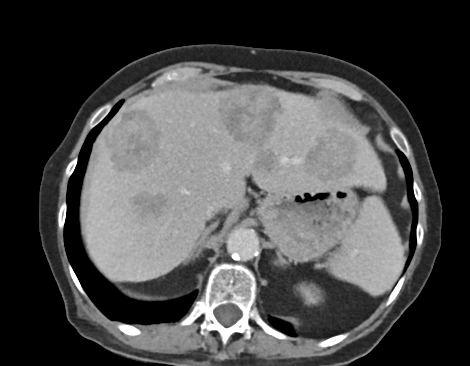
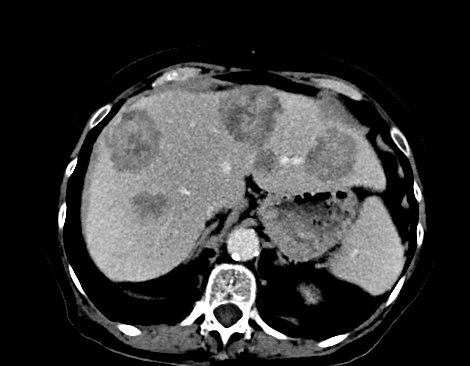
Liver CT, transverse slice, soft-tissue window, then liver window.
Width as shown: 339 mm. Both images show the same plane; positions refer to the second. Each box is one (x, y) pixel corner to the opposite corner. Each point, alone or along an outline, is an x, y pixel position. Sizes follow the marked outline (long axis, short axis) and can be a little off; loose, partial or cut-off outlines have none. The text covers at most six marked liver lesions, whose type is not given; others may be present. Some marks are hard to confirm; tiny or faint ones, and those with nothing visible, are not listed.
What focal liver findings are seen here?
There are five marked areas on this slice; they are parts of four liver lesions. (1) Hypoattenuating mass in the left liver lobe, 6.5 x 4.4 cm overall, within (218, 86) to (281, 173). (2) 4.7 x 4.0 cm rounded hypoattenuating lesion in the liver, within (104, 111) to (160, 171). (3a) 4.3 x 3.6 cm rounded hypoattenuating part in the left lobe, within (305, 127) to (357, 185). (4) 2.8 x 2.1 cm ovoid hypoattenuating focal lesion in the liver, within (131, 192) to (168, 220). (3b) Mildly hypoattenuating part, in the left liver lobe, at (327, 114).
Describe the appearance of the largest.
Lesion 1 is hypoattenuating to the liver parenchyma by about 30 HU (70 versus 100 HU). Its outline is notched, as when neighboring lesions touch.